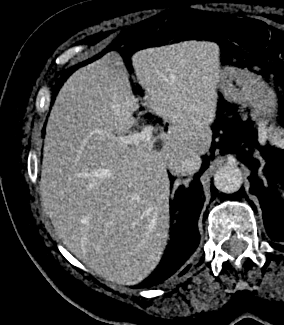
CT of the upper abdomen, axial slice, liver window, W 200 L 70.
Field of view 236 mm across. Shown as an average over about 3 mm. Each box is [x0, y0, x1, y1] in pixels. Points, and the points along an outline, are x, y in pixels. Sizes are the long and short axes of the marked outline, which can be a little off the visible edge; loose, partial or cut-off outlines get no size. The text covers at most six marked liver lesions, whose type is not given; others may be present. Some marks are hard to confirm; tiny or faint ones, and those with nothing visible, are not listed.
- Findings: This slice shows two marked liver lesions. (1) Hypoattenuating lesion in the right hepatic lobe, toward the front, abutting the liver capsule, at (114, 64). (2) 10 x 8 mm hypoattenuating lesion in the liver, outline 157,140 161,140 163,143 162,148 160,150 153,149 153,145.
- Appearance: Lesion 1 is hypoattenuating to the liver parenchyma by about 20 HU (60 versus 80 HU).
- Impression: Two liver lesions on this slice.